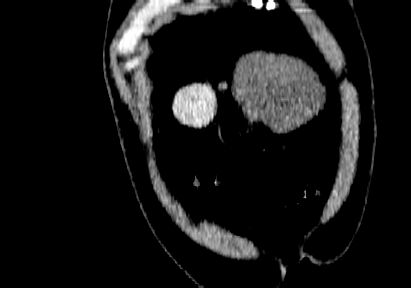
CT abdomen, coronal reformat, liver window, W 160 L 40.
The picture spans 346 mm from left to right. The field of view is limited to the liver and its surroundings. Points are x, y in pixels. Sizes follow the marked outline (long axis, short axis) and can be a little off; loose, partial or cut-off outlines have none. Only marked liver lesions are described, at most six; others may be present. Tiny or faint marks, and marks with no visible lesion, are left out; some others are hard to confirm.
{"findings": "This plane shows two marked areas that join into one lesion outside it. (1a) Part, in the left hepatic lobe, at (195, 99). (1b) Part, in the left liver lobe, at (186, 122)."}